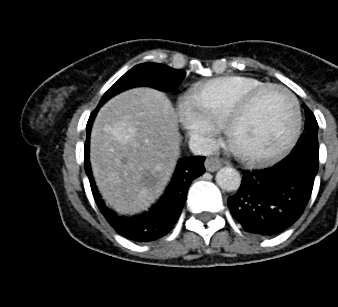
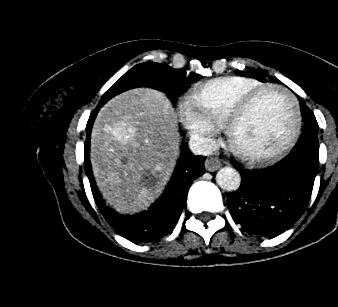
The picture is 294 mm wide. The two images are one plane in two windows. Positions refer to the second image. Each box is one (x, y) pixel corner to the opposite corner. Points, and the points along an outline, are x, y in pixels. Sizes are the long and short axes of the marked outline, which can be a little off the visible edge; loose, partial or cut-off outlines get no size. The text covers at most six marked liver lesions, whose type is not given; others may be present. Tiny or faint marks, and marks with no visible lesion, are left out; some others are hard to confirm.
CT of the liver with intravenous contrast, portal venous phase, axial image, shown in an abdominal window and a narrow liver window.
On this image: Two focal liver lesions are marked on this slice. (1) Rounded hypoattenuating, poorly enhancing focal lesion, in the right hepatic lobe, at (150, 180). It is larger on the slices below. (2) Hyperattenuating lesion in the right liver lobe, at (124, 133). Lesion 1 is hypoattenuating to the liver parenchyma by about 35 HU (50 versus 85 HU).
Impression: Two liver lesions in the right lobe on this slice.